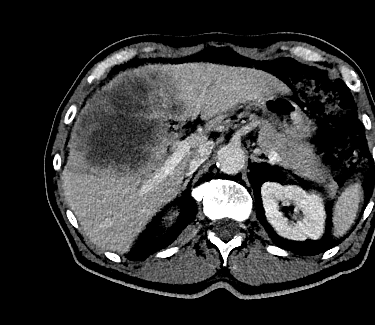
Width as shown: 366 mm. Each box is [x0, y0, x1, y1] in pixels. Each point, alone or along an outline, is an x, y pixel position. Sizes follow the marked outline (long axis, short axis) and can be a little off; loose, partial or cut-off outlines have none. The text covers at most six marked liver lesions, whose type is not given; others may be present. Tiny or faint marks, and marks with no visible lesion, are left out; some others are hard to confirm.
CT of the liver with intravenous contrast, portal venous phase, axial image, narrow liver window (level 80, width 180 HU).
This slice shows a hypoattenuating, poorly enhancing mass mostly in the right hepatic lobe, about 127 by 88 mm. Its attenuation is about 40 HU; the adjacent liver is about 85 HU. Location on the image: [76, 69, 185, 177].